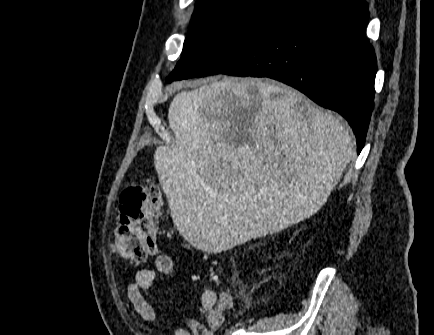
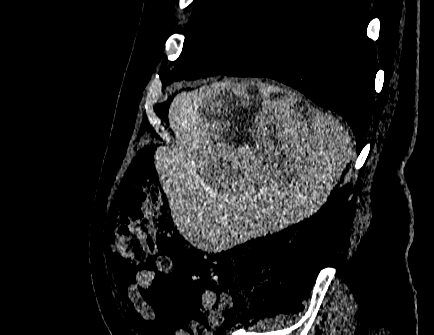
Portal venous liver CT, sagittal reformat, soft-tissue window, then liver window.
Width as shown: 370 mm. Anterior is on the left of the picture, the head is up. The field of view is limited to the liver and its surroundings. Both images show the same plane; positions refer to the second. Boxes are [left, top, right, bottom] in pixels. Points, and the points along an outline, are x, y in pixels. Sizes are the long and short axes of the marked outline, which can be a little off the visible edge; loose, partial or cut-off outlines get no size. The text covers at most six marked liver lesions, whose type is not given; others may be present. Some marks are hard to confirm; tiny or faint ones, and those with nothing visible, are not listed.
Description: This plane shows a large hypoattenuating mass lesion in the right lobe, abutting the liver capsule. Its attenuation is about 75 HU; the adjacent liver is about 95 HU. It enhances only in part, measuring from about 30 to 105 HU. Location on the image: (267, 131).
IMPRESSION: Large hypoattenuating mass lesion in the right lobe on this plane.